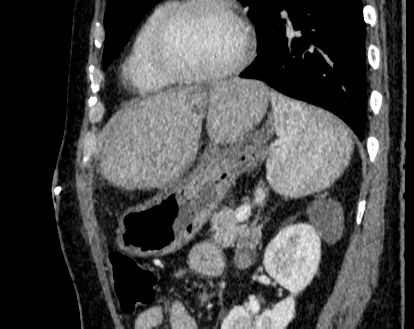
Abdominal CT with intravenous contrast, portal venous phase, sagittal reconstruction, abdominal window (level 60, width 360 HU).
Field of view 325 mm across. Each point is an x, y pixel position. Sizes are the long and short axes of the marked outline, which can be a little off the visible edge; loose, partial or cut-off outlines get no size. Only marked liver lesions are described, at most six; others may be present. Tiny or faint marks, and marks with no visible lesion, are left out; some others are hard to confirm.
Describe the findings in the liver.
There is a hypoattenuating lesion in the left liver lobe, measuring about 21 x 17 mm.
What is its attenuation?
Its attenuation is about 70 HU; the adjacent liver is about 90 HU.
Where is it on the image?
It lies at (198, 98).